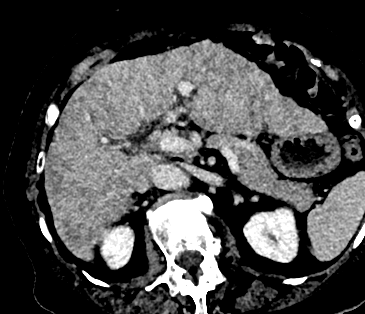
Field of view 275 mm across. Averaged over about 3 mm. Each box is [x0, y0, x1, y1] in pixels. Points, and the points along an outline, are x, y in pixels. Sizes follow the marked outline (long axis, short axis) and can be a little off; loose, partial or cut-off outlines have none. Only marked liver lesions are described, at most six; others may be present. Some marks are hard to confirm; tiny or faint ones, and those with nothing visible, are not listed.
Portal venous abdominal CT, axial image, liver window, W 160 L 80.
This slice shows a hypoattenuating focal lesion in the right hepatic lobe, toward the back. It is hypoattenuating to the liver parenchyma by about 20 HU (70 versus 90 HU). Position: (73, 236).